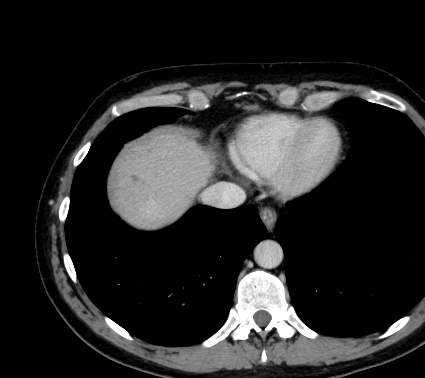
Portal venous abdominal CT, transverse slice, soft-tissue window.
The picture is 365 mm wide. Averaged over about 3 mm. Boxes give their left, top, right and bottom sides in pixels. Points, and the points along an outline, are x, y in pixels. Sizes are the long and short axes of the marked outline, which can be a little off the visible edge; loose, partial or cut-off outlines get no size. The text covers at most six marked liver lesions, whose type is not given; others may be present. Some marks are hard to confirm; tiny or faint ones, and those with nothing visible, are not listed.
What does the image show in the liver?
A hypoattenuating focal lesion is seen in the right liver lobe; it measures about 4 mm on this slice. At this size it is too small to characterize.
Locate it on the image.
Its bounding box is left=133, top=176, right=136, bottom=179.